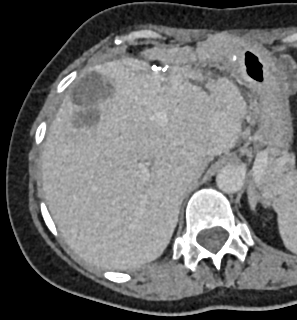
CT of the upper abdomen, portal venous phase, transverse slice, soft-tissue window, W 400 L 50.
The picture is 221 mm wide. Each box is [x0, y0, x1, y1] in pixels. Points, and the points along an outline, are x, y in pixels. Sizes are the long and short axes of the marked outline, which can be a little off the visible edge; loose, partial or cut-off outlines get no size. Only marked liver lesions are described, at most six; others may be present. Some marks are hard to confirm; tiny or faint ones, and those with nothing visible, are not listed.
Findings: A hypoattenuating lesion is seen in the right lobe, anteriorly; it measures about 45 x 30 mm on this slice. It is hypoattenuating to the liver parenchyma by about 70 HU (35 versus 105 HU). Its margin is well defined. Its outline runs through 91,72 96,72 109,78 114,86 114,92 113,95 102,105 100,119 97,124 91,128 78,129 73,124 73,115 76,110 76,106 73,103 70,94 75,83 85,74.
IMPRESSION: Hypoattenuating lesion in the right lobe, 4.5 cm on this slice.